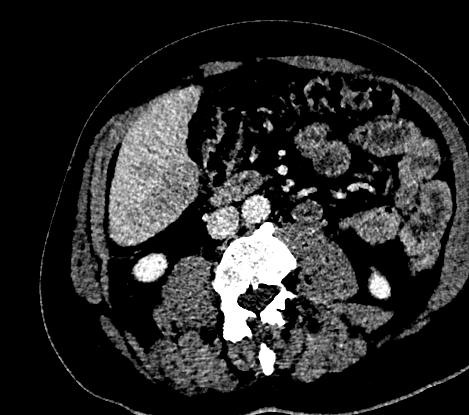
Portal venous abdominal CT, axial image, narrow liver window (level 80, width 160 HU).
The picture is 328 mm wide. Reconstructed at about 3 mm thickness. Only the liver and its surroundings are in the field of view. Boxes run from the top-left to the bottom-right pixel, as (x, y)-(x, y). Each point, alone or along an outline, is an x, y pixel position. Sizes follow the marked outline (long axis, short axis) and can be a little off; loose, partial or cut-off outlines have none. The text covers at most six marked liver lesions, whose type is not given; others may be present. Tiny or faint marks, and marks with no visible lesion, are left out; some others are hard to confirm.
- Findings: Two focal liver lesions are marked on this slice. (1) Hypoattenuating mass lesion, in the liver, at (175, 188). (2) 1.5 x 1.2 cm ovoid hypoattenuating lesion in the right hepatic lobe, outline (143, 162) (149, 163) (155, 168) (155, 176) (150, 178) (143, 178) (138, 175) (136, 167).
- Appearance: Lesion 1 measures about 80 HU against about 105 HU in the liver around it.
- Impression: Multiple liver lesions.